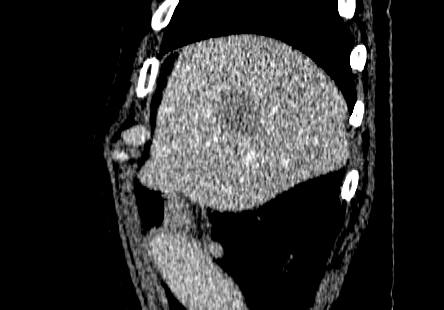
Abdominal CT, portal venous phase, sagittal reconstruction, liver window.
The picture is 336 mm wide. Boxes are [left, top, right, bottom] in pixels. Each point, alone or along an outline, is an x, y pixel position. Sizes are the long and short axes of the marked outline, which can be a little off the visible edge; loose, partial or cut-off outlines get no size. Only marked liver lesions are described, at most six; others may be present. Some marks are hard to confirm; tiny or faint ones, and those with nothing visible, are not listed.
{"findings": "There is a rounded hypoattenuating mass in the right liver lobe, measuring about 3.9 x 3.3 cm.", "appearance": "It is hypoattenuating to the liver parenchyma by about 25 HU (75 versus 100 HU).", "position": "Its bounding box is [213, 89, 259, 136].", "impression": "Rounded hypoattenuating mass, 3.9 cm, in the right liver lobe."}